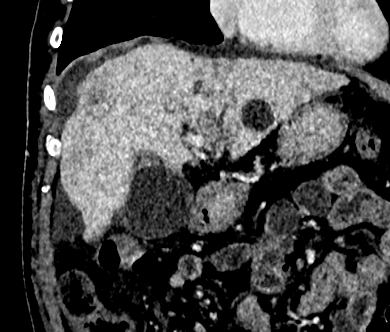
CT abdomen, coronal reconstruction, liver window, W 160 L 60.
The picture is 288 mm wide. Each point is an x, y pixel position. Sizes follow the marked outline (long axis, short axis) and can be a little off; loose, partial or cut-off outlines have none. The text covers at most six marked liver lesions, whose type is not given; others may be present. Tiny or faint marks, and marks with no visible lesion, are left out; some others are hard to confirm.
{"findings": "This plane shows four marked areas, which belong to three liver lesions. (1a) Large mildly hypoattenuating part, in the left liver lobe, at (209, 121). (2) Hypoattenuating focal lesion, 2.5 x 2.3 cm, in the left hepatic lobe, at (257, 115). (3) 2.1 x 1.7 cm faintly hypoattenuating lesion in the right lobe, at (95, 93). (1b) Hypoattenuating part in the left liver lobe, at (214, 63).", "appearance": "Part 1a measures about 65 HU against about 80 HU in the liver around it. Its attenuation is heterogeneous, from about 30 to 95 HU. It may consist of adjoining lesions.", "impression": "Multiple liver lesions in both lobes. All are hypoattenuating to the liver."}